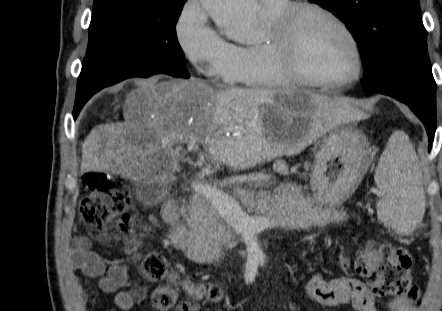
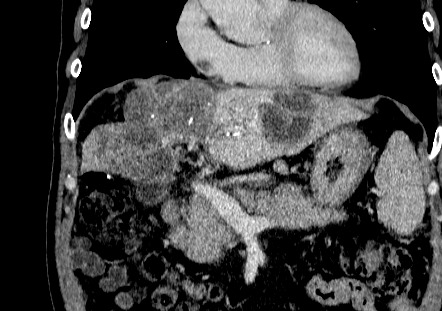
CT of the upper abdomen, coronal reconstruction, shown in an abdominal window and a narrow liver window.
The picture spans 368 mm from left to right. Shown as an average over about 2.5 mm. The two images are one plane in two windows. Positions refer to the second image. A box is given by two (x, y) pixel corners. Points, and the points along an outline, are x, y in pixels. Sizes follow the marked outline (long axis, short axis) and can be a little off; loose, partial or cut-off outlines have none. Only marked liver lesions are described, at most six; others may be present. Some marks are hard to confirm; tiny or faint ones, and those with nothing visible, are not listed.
Description: This plane shows two marked areas that join into one lesion outside it. (1a) Large hypoattenuating part mainly in the right lobe, at (135, 148). (1b) Rounded hypoattenuating part, 53 x 47 mm, in the left hepatic lobe, within (259, 85)-(315, 147). Part 1a is hypoattenuating to the liver parenchyma by about 20 HU (45 versus 65 HU). It may consist of adjoining lesions.